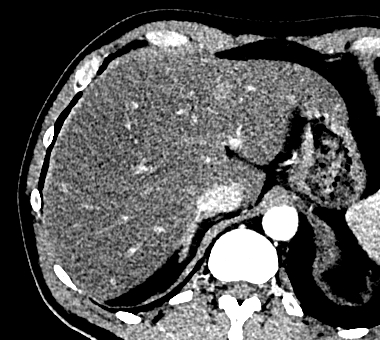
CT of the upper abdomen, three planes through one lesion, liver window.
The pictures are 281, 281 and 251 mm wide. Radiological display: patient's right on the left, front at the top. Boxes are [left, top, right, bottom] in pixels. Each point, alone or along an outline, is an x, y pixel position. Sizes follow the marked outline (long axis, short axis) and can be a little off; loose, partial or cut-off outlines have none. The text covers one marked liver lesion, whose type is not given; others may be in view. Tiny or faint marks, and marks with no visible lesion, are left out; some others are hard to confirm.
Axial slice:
This slice shows a round focal lesion in the left hepatic lobe, about 13 x 12 mm. Its outline runs through 219,84 224,84 227,86 229,91 227,97 223,98 213,95 213,90.
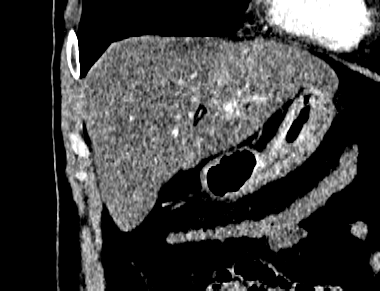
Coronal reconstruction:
It lies at (222, 77).
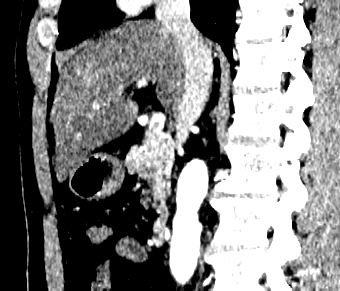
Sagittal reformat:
Position: (91, 77).
IMPRESSION: Round focal lesion in the left hepatic lobe.